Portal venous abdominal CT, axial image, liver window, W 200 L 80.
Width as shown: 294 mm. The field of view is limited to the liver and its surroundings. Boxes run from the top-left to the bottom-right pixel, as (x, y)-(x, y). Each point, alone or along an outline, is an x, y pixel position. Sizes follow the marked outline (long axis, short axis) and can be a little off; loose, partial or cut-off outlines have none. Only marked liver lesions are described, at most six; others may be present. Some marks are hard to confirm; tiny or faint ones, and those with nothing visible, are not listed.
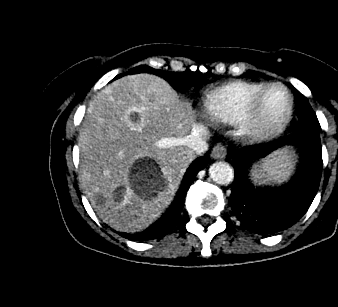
This slice shows four marked liver lesions. (1) 38 by 35 mm poorly enhancing, hypoattenuating mass mainly in the right lobe, outline (144, 157) (149, 157) (154, 159) (159, 164) (162, 172) (168, 179) (168, 184) (166, 188) (156, 197) (150, 200) (145, 200) (137, 196) (130, 189) (128, 182) (128, 174) (131, 165) (136, 160). (2) Ovoid hypoattenuating, poorly enhancing lesion, 16 by 12 mm, in the right hepatic lobe, posteriorly, outline (119, 186) (125, 187) (125, 194) (122, 201) (116, 202) (112, 199) (112, 194) (113, 191). (3) Round poorly enhancing, hypoattenuating lesion, 12 by 10 mm, in the right lobe, posteriorly, outline (97, 194) (100, 194) (106, 198) (106, 202) (104, 205) (97, 205) (94, 202) (94, 197). (4) Poorly enhancing, hypoattenuating focal lesion in the liver, at (134, 117). Lesion 1 measures about 35 HU against about 85 HU in the liver around it.